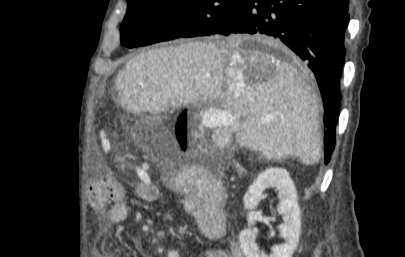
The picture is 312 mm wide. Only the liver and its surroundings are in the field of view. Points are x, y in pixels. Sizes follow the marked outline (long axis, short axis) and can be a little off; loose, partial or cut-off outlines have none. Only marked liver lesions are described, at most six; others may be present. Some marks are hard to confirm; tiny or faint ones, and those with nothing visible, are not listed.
CT of the upper abdomen with intravenous contrast, portal venous phase, sagittal reformat, soft-tissue window, W 400 L 40.
This plane shows a hypoattenuating, poorly enhancing mass in the right liver lobe, about 3.1 x 2.8 cm. It measures about 60 HU against about 105 HU in the liver around it.